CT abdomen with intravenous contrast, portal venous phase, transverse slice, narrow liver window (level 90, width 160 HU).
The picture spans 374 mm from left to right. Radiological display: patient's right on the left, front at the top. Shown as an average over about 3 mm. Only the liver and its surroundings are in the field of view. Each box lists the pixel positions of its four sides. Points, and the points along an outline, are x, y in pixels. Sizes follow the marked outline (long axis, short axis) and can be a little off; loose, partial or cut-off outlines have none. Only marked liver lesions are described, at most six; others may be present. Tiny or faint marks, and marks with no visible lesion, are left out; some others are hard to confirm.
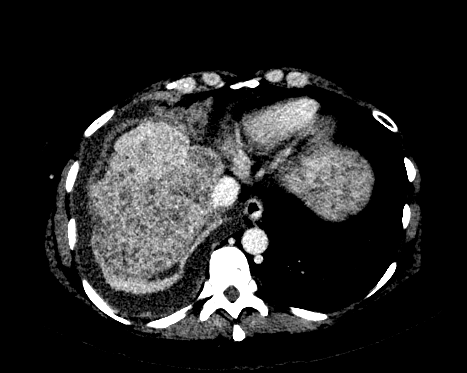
FINDINGS: One marked liver lesion appears as at least two separate parts on this slice. (1a) Large lobulated mildly hypoattenuating part mostly in the right hepatic lobe, at (182, 193). (1b) Hypoattenuating part in the right hepatic lobe, at (121, 177). Part 1a's attenuation is about 95 HU; the adjacent liver is about 105 HU. It may consist of adjoining lesions.